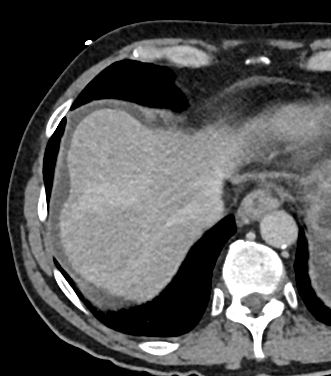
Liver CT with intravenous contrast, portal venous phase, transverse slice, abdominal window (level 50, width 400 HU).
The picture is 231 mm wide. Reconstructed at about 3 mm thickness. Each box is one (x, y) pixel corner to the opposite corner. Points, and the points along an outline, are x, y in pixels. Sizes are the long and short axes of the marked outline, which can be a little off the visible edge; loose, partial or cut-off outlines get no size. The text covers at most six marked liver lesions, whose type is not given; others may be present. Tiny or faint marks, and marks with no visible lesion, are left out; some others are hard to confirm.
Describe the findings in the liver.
A mass lesion with heterogeneous contrast enhancement is seen in the right lobe; it measures about 60 by 47 mm on this slice.
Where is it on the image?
Its outline runs through 135,206 142,207 151,223 152,245 146,256 131,268 114,273 95,273 88,269 77,259 71,249 69,243 69,226 71,222 86,212 101,212 109,209 124,209.